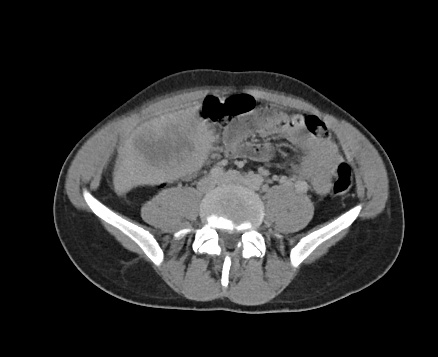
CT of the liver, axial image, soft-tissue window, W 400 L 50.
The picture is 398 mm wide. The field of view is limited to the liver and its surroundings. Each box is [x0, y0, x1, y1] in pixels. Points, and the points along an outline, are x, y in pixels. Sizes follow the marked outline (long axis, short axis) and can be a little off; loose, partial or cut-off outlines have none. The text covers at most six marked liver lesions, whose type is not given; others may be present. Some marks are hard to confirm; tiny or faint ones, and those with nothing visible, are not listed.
This slice shows a hypoattenuating mass lesion mostly in the right hepatic lobe, about 56 by 38 mm. Its attenuation is about 45 HU; the adjacent liver is about 70 HU. It lies within [133, 123, 193, 168].